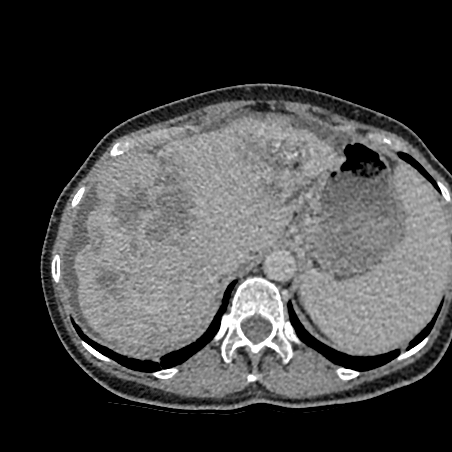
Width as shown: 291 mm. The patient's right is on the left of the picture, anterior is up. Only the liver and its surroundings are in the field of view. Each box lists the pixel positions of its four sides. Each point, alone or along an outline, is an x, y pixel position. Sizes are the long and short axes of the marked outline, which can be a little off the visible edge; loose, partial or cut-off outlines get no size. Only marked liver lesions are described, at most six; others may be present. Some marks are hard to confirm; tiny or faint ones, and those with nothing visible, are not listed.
Abdominal CT, portal venous phase, transverse slice, soft-tissue window, W 400 L 50.
There are at least three marked areas on this slice; they are parts of at least two liver lesions. (1a) Hypoattenuating part, 6.2 x 5.2 cm, mainly in the right lobe, outline (169, 154) (177, 155) (185, 165) (185, 185) (192, 194) (195, 204) (196, 219) (193, 227) (186, 235) (176, 241) (161, 244) (150, 242) (142, 236) (132, 237) (123, 233) (116, 228) (110, 214) (113, 199) (125, 183) (130, 180) (151, 181) (158, 173) (159, 158). (2) Lobulated hypoattenuating lesion mostly in the left hepatic lobe, at (276, 158). (1b) Hypoattenuating, poorly enhancing part, 1.8 x 1.7 cm, in the right lobe, outline (101, 267) (113, 268) (120, 275) (115, 290) (111, 293) (101, 291) (96, 285) (95, 275) (97, 270). Part 1a measures about 55 HU against about 90 HU in the liver around it. It is partially enhancing, ranging from about 25 to 95 HU.